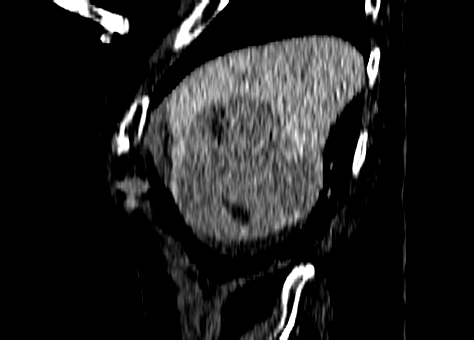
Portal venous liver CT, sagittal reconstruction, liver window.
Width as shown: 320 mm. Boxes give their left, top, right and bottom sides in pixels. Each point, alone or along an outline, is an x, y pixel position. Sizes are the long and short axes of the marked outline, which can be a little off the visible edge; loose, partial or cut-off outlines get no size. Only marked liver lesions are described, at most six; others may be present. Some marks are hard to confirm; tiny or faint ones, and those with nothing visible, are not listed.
FINDINGS: There is a large lobulated hypoattenuating lesion in the right lobe, subcapsular. Its attenuation is about 90 HU; the adjacent liver is about 125 HU. It shows heterogeneous contrast enhancement, from about 45 to 110 HU. It may consist of adjoining lesions. Location on the image: (239, 184).
Conclusion: Large lobulated hypoattenuating lesion in the right lobe on this plane.